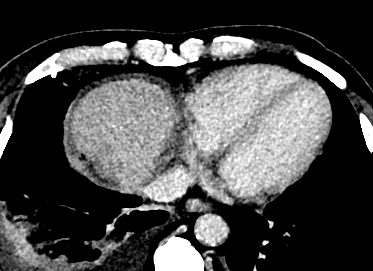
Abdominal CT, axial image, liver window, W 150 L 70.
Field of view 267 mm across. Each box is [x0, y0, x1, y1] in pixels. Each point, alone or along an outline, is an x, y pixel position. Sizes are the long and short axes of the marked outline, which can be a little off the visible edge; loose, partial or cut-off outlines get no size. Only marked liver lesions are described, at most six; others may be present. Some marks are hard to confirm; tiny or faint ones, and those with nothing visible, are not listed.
FINDINGS: No marked lesion here.